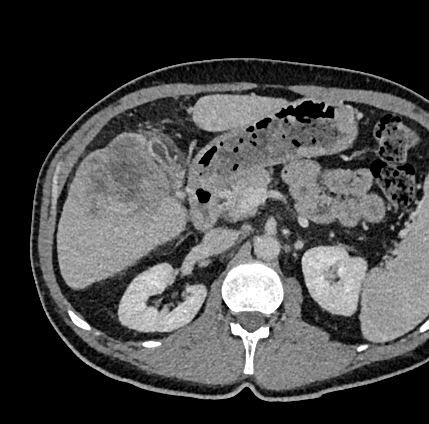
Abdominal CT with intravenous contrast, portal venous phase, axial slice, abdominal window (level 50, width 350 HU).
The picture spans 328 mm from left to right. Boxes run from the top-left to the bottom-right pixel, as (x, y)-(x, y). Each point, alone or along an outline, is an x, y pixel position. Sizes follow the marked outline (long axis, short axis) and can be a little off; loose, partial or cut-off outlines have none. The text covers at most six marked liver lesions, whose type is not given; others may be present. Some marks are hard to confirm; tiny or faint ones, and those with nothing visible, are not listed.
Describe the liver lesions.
A hypoattenuating mass is seen mainly in the right lobe, abutting the liver capsule; it measures about 70 x 67 mm on this slice.
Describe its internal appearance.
Its attenuation is about 50 HU; the adjacent liver is about 85 HU. It enhances only in part, measuring from about 20 to 85 HU.
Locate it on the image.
Its outline runs through (123, 135) (134, 136) (142, 142) (153, 154) (157, 165) (167, 180) (167, 190) (159, 203) (157, 211) (147, 219) (140, 219) (130, 216) (113, 208) (93, 215) (88, 213) (86, 208) (79, 202) (79, 196) (83, 189) (80, 175) (85, 161) (93, 153) (103, 150) (117, 138).